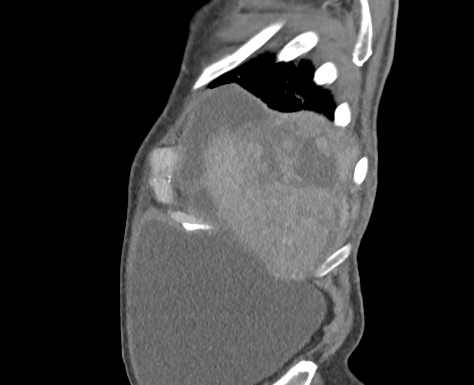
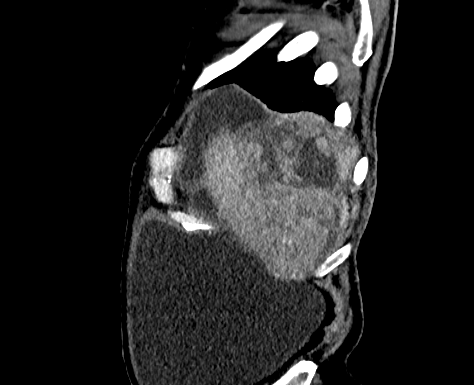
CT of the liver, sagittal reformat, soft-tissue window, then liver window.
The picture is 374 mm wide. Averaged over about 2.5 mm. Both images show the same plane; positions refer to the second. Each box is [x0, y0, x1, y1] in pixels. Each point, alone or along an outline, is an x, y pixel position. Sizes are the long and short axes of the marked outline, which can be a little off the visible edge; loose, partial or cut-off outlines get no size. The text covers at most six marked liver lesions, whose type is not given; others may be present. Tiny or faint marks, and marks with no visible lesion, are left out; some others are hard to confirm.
This plane shows at least two marked areas that join into one lesion outside it. (1a) Large hypoattenuating part, in the right hepatic lobe, at (282, 158). (1b) Lobulated slightly hypoattenuating part in the right liver lobe, toward the back, at (328, 218). Part 1a is hypoattenuating to the liver parenchyma by about 20 HU (40 versus 60 HU). It is heterogeneous, ranging from about 15 to 70 HU.